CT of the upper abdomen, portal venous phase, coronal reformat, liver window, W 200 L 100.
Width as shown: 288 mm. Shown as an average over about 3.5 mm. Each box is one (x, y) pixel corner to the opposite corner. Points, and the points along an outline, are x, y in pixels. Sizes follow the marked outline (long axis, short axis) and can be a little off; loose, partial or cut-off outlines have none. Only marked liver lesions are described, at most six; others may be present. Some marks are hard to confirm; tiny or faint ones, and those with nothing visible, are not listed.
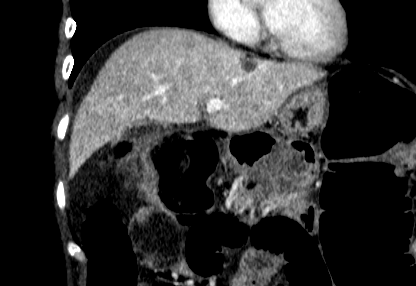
This plane shows a rounded hypoattenuating lesion in the left liver lobe, about 1.3 x 1.2 cm. Its attenuation is about 65 HU; the adjacent liver is about 135 HU. Its edge follows 245,55 251,55 257,62 257,66 254,70 246,71 242,67 241,58.